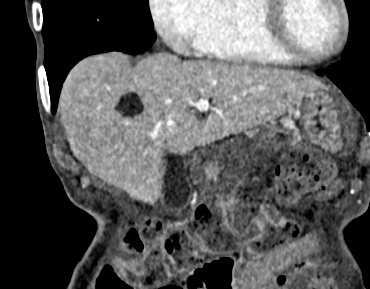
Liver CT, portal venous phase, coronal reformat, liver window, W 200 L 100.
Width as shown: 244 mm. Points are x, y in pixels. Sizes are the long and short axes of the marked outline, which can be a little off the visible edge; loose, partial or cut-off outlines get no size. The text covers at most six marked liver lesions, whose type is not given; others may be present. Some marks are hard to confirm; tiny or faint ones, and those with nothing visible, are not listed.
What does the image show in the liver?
There is a round hypoattenuating lesion in the liver, measuring about 18 x 17 mm.
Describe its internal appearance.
It is hypoattenuating to the liver parenchyma by about 90 HU (30 versus 120 HU). It is well defined.